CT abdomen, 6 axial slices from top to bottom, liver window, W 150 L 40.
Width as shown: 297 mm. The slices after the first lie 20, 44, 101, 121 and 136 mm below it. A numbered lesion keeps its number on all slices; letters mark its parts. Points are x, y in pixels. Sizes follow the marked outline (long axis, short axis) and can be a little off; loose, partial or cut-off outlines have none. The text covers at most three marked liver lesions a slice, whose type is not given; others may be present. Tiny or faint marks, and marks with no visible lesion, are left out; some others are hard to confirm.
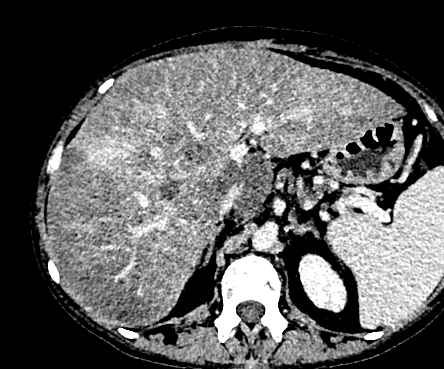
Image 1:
This slice shows at least eight marked areas, which belong to at least two liver lesions. (1a) Lobulated slightly hypoattenuating part, in the right hepatic lobe, toward the back, at (130, 308). (2a) Faintly hypoattenuating part, in the liver, at (172, 143). (1b) Lobulated mildly hypoattenuating part in the liver, at (246, 175). Part 1a's attenuation is about 30 HU; the adjacent liver is about 45 HU. It may consist of adjoining lesions.
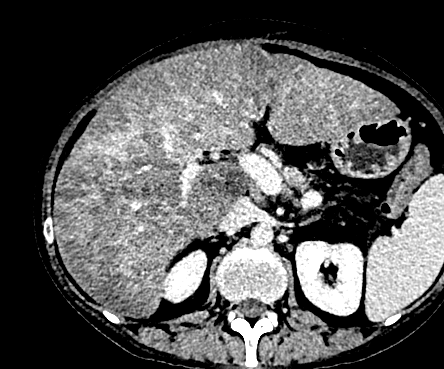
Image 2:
This slice shows at least three marked areas, which belong to at least two liver lesions. (1a) Large heterogeneous part mostly in the right hepatic lobe, at (148, 176). (1b) Lobulated hypoattenuating part, in the right liver lobe, toward the back, subcapsular, at (107, 288). (2) Hypoattenuating lesion, in the right liver lobe, anteriorly, at (102, 125). It is larger on the slices above. Part 1a is heterogeneous, ranging from about 15 to 75 HU. It may consist of adjoining lesions.
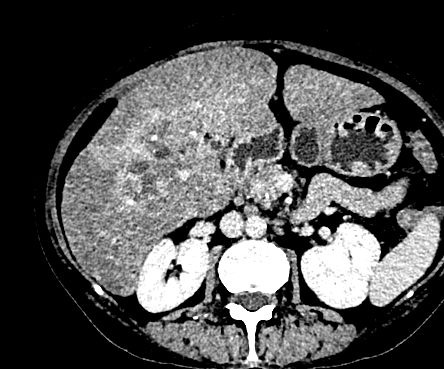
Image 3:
One marked liver lesion appears as at least three separate parts on this slice. (1a) Large heterogeneous part mainly in the right lobe, at (91, 186). (1b) Hypoattenuating part, mainly in the right lobe, at (119, 127). (1c) Hypoattenuating part, in the liver, at (183, 150). Part 1a could be a cluster of lesions or two adjacent lesions that have merged.
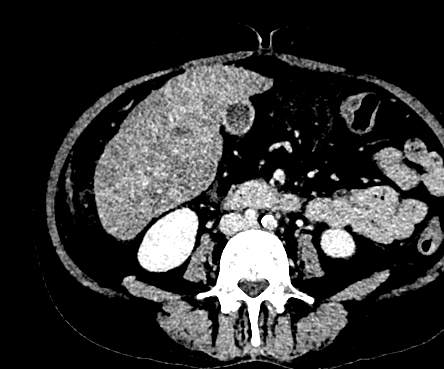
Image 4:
(3) There is a hypoattenuating lesion in the liver, measuring about 10 by 7 mm. It measures about 20 HU against about 55 HU in the liver around it. It lies at (179, 131).
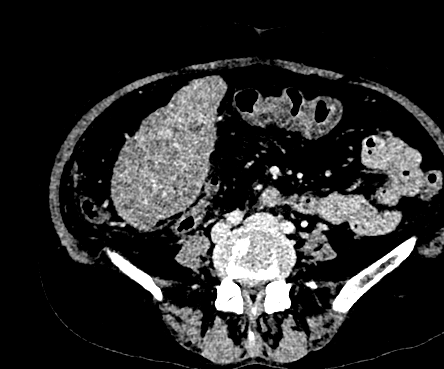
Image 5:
(3) An oval hypoattenuating focal lesion is seen in the liver; it measures about 11 by 7 mm on this slice. It is hypoattenuating to the liver parenchyma by about 30 HU (25 versus 55 HU). Location on the image: (196, 129).
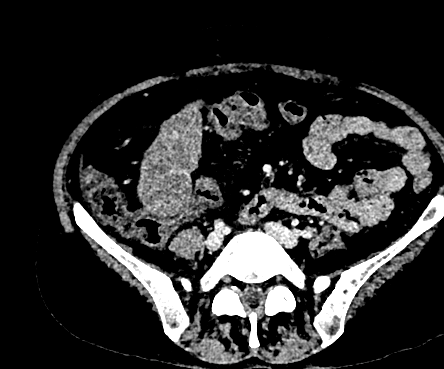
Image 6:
(4) This slice shows a hypoattenuating lesion in the liver. It measures about 30 HU against about 50 HU in the liver around it. Position: (181, 149).
Impression: Marked liver lesions in both lobes, with areas that join one another between slices.